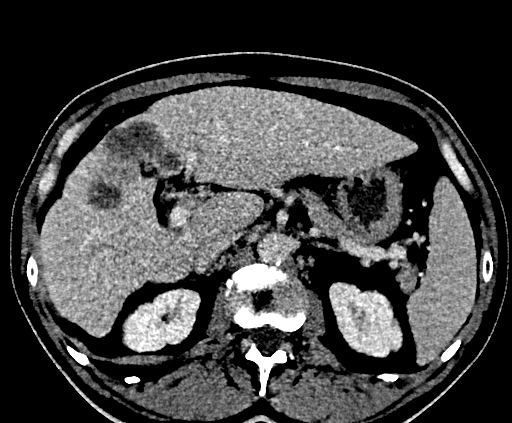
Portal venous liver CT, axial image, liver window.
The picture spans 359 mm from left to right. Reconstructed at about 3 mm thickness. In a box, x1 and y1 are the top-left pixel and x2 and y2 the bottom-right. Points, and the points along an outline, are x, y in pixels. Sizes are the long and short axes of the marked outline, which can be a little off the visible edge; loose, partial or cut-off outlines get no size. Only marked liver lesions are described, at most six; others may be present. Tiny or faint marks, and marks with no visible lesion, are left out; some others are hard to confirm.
One marked liver lesion appears as two separate parts on this slice. (1a) Hypoattenuating, poorly enhancing part, mostly in the right hepatic lobe, at (123, 147). This slice passes near its lower end. (1b) Poorly enhancing, hypoattenuating part in the right lobe, at (103, 194). It is larger on the slices above. Part 1a is hypoattenuating to the liver parenchyma by about 45 HU (50 versus 95 HU). It could be a cluster of lesions or two adjacent lesions that have merged.